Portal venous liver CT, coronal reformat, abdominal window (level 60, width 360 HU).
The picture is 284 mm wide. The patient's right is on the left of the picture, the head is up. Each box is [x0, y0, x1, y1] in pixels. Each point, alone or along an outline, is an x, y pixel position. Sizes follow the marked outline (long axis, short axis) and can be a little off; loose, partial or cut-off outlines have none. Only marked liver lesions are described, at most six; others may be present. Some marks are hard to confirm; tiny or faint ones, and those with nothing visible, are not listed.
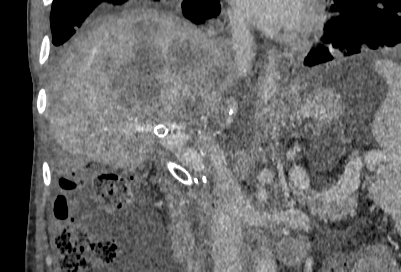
One marked liver lesion appears as at least two separate parts on this plane. (1a) Large hypoattenuating, poorly enhancing part mainly in the right lobe, at (136, 83). (1b) Hypoattenuating part, in the liver, at (191, 110). Part 1a measures about 45 HU against about 75 HU in the liver around it. It may consist of adjoining lesions.